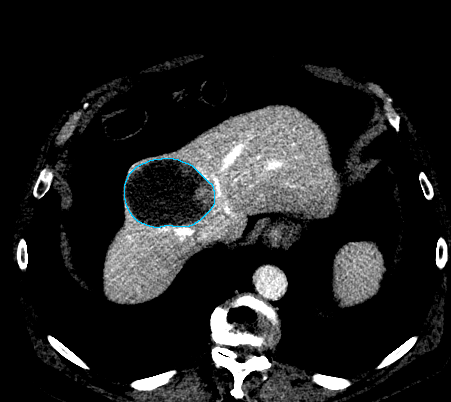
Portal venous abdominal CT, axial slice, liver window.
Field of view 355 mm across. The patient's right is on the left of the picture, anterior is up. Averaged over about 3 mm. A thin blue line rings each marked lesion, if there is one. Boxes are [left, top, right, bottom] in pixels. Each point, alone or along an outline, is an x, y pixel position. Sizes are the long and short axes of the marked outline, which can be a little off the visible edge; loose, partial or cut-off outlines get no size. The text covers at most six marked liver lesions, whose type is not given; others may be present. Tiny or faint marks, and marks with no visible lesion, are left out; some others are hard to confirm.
There is an oval hypoattenuating mass in the liver, measuring about 71 x 54 mm. It is hypoattenuating to the liver parenchyma by about 95 HU (35 versus 130 HU). It is partially enhancing. Its margin is well defined.